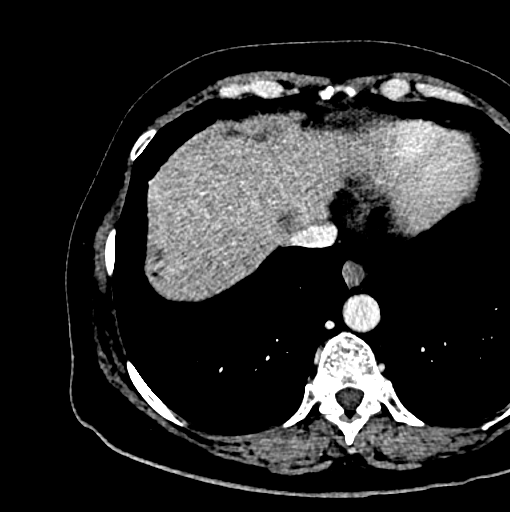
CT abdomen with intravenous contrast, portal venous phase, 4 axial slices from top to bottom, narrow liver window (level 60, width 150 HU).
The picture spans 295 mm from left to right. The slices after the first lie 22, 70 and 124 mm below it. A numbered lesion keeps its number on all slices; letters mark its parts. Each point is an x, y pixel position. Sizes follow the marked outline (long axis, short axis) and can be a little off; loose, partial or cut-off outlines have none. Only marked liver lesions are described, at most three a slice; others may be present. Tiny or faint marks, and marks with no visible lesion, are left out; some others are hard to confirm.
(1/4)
(1) Hypoattenuating lesion in the liver. It is hypoattenuating to the liver parenchyma by about 25 HU (55 versus 80 HU). It lies at (289, 221).
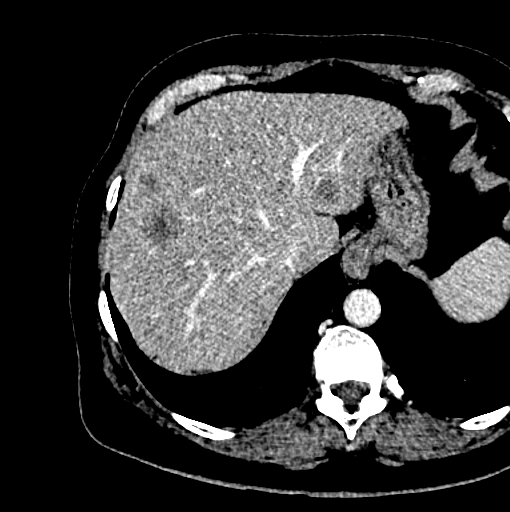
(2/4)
Three marked liver lesions are seen on this slice. (2) Rounded hypoattenuating focal lesion, 2.4 x 2.2 cm, in the right lobe, at (162, 226). (3) Round hypoattenuating lesion, 1.4 x 1.3 cm, in the left lobe, at (327, 191). (4) Round hypoattenuating lesion, 1.1 x 0.9 cm, in the right liver lobe, at (148, 180). Lesion 2 measures about 50 HU against about 75 HU in the liver around it.
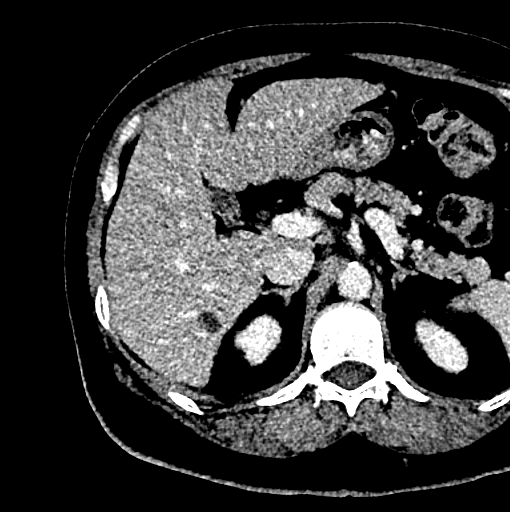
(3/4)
(5) An oval hypoattenuating lesion is seen in the right lobe; it measures about 1.4 x 1.1 cm on this slice. It measures about 10 HU against about 80 HU in the liver around it. It is well circumscribed. Position: (209, 322).
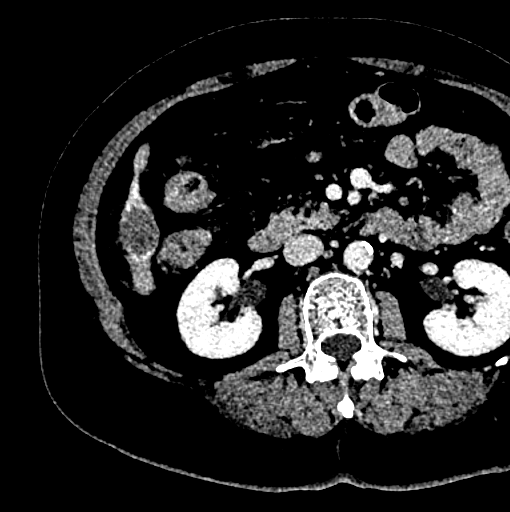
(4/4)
(6) This slice shows a lesion in the right liver lobe, about 2.5 x 2.2 cm.
IMPRESSION: Six marked liver lesions are seen on these slices in both lobes. The largest spans 23 mm transverse, 25 mm anteroposterior and 24 mm craniocaudal, volume about 6.9 mL.